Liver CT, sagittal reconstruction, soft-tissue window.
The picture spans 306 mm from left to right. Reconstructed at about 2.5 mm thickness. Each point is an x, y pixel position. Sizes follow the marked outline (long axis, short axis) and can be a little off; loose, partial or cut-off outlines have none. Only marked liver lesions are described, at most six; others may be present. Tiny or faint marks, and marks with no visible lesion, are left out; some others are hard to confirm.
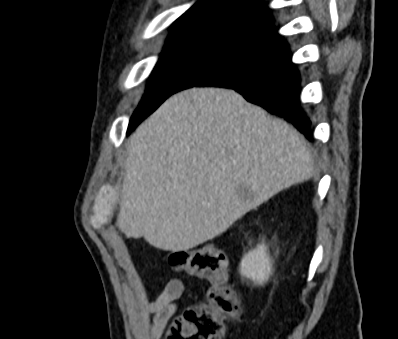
{"findings": "Hypoattenuating lesion in the right hepatic lobe, about 1.8 x 1.4 cm.", "appearance": "Its attenuation is about 55 HU; the adjacent liver is about 85 HU.", "impression": "Hypoattenuating lesion in the right hepatic lobe, up to 1.8 cm here."}